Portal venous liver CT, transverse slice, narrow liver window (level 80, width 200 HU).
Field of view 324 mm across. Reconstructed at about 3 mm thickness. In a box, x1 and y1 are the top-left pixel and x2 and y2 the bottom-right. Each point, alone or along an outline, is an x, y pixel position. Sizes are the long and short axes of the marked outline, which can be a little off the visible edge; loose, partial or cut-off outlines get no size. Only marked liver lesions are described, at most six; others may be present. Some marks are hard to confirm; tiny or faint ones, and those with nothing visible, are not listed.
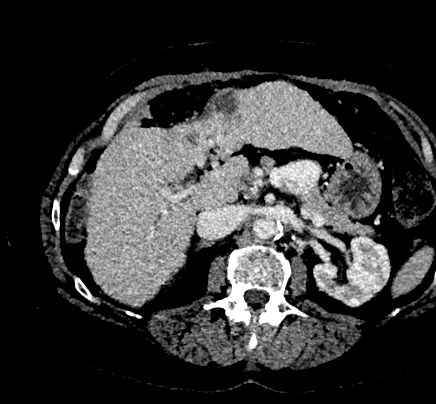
{"findings": "This slice shows two marked liver lesions. (1) 21 x 19 mm hypoattenuating, poorly enhancing focal lesion in the left hepatic lobe, outline 227,92 232,93 237,101 237,108 230,118 225,118 214,111 211,107 211,100 213,97. (2) Hypoattenuating focal lesion, 9 mm, in the liver, outline 188,134 196,135 195,143 191,143 186,139 186,136.", "appearance": "Lesion 1 measures about 45 HU against about 105 HU in the liver around it.", "impression": "Two liver lesions, the largest 2.1 cm on this slice."}